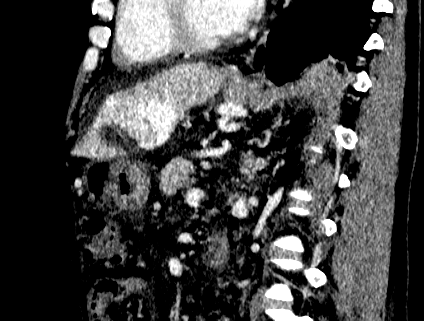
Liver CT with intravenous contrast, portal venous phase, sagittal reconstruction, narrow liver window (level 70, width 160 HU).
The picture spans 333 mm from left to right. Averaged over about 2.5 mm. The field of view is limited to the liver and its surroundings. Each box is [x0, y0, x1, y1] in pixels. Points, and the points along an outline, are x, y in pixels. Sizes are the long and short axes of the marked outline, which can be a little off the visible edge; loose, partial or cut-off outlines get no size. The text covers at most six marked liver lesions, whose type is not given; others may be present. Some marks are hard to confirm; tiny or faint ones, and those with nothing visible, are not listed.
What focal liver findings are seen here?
This plane shows an ovoid hypoattenuating mass in the left hepatic lobe, about 30 by 18 mm.
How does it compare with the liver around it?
It is hypoattenuating to the liver parenchyma by about 75 HU (30 versus 105 HU).
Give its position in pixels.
Outline: 111,124 119,125 123,129 125,129 128,132 128,134 135,140 135,144 127,149 116,148 106,144 101,137 101,127 104,125.